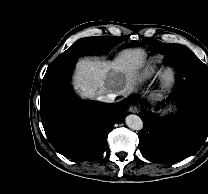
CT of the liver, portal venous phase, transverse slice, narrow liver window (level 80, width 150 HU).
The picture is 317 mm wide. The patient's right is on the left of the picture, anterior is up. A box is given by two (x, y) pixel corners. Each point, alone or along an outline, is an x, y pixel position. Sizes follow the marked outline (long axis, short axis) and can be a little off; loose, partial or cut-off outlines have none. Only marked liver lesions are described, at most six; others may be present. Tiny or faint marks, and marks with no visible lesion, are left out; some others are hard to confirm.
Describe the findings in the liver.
There is a rounded hypoattenuating mass mainly in the left lobe, measuring about 38 x 36 mm.
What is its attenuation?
It is hypoattenuating to the liver parenchyma by about 25 HU (70 versus 95 HU).
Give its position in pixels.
Its bounding box is (104, 69)-(126, 92).